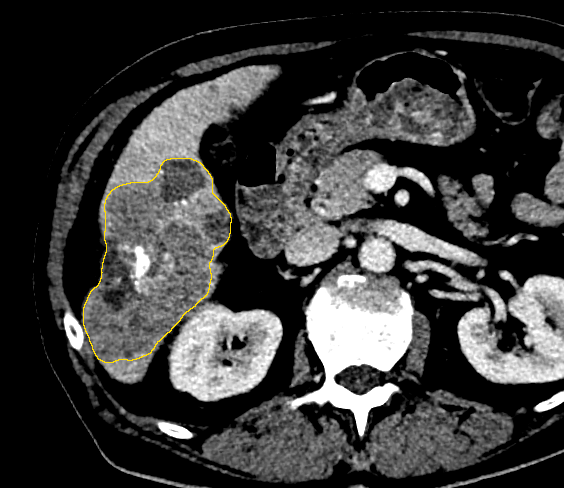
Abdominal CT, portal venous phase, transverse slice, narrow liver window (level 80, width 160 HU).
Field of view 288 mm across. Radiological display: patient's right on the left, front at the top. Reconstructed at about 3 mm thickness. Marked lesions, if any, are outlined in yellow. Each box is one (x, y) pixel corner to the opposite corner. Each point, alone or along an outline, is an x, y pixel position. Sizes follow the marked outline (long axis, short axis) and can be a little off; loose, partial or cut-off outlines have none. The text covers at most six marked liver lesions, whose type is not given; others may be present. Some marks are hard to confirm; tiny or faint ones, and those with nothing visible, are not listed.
Hypoattenuating lesion in the right liver lobe, subcapsular, about 11.2 x 6.3 cm. It measures about 70 HU against about 105 HU in the liver around it. It is heterogeneous, ranging from about 35 to 105 HU. It contains markedly hyperattenuating material (over 300 HU) at (140, 260).